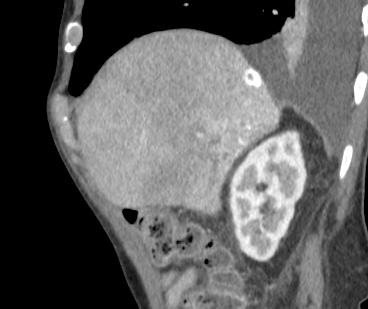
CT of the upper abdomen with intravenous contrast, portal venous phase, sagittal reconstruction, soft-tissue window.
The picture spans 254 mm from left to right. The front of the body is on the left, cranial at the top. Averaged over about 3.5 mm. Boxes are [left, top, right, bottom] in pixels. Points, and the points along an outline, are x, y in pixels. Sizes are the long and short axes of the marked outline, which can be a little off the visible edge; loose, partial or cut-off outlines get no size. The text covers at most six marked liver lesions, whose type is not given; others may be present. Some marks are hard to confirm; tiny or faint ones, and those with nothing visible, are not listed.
FINDINGS: At least two marked liver lesions are seen on this plane. (1) Hypoattenuating mass lesion, 44 by 29 mm, in the right lobe, within [143, 149, 195, 202]. (2) Hyperattenuating lesion in the right liver lobe, at (252, 77). Lesion 1 is hypoattenuating to the liver parenchyma by about 20 HU (85 versus 105 HU).
Summary: Multiple liver lesions in the right lobe, up to 4.4 cm here.